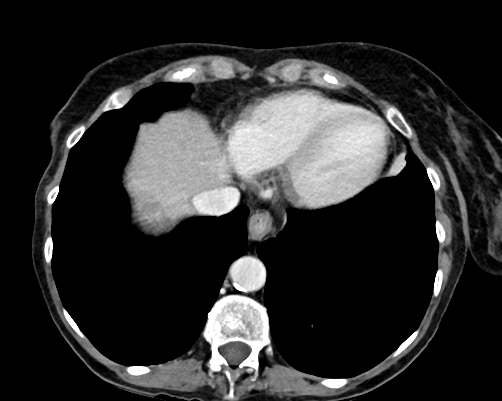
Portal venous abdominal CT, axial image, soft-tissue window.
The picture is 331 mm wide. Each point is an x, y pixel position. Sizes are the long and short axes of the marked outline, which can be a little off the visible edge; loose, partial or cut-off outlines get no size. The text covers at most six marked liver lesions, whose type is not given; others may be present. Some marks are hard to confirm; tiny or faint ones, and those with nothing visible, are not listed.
A hypoattenuating focal lesion is seen in the liver. It is larger on the slices below. It is hypoattenuating to the liver parenchyma by about 35 HU (85 versus 120 HU). Position: (146, 208).